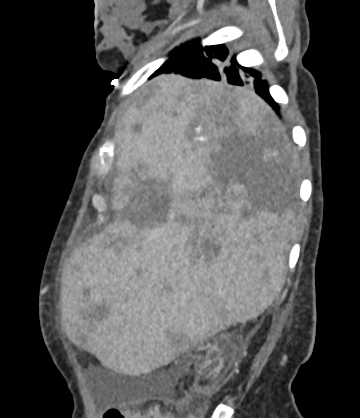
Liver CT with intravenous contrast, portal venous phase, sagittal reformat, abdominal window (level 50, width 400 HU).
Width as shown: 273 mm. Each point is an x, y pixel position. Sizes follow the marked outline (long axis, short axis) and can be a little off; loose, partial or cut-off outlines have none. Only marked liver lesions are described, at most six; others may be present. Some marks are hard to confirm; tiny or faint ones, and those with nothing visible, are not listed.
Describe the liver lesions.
This plane shows at least 11 marked areas, which belong to at least eight liver lesions. (1a) Large hypoattenuating part, in the right hepatic lobe, at (248, 171). (1b) Hypoattenuating, poorly enhancing part, 56 by 37 mm, in the right liver lobe, at (148, 201). (2) Lobulated hypoattenuating, poorly enhancing mass lesion, in the right hepatic lobe, toward the front, at (94, 313). (3) 19 by 15 mm hypoattenuating focal lesion in the right lobe, at (178, 341). (4) 23 by 10 mm hypoattenuating lesion in the right lobe, at (142, 98). (5) Hypoattenuating focal lesion, 9 mm, in the right liver lobe, at (135, 127).
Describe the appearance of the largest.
Part 1a's attenuation is about 50 HU; the adjacent liver is about 95 HU. It enhances only in part, measuring from about 30 to 95 HU. It may consist of adjoining lesions.